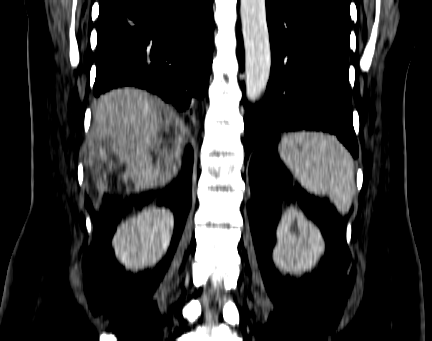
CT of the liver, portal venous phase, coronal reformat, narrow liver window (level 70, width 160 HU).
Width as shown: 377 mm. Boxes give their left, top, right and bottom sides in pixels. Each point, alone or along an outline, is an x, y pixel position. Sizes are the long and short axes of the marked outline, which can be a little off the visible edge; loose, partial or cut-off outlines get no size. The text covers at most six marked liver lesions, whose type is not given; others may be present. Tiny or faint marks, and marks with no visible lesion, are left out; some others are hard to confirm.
{"findings": "Two marked liver lesions are seen on this plane. (1) Hypoattenuating lesion, in the right lobe, abutting the liver capsule, at (106, 172). This plane passes near its edge. (2) Hypoattenuating mass lesion, mainly in the right lobe, abutting the liver capsule, at (166, 152).", "appearance": "Lesion 1's attenuation is about 40 HU; the adjacent liver is about 70 HU. It enhances only in part, measuring from about 0 to 70 HU.", "impression": "Two liver lesions in the right lobe on this plane."}